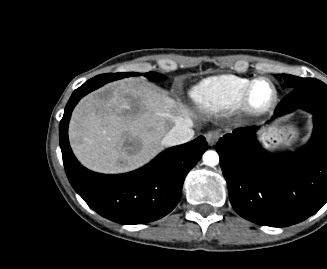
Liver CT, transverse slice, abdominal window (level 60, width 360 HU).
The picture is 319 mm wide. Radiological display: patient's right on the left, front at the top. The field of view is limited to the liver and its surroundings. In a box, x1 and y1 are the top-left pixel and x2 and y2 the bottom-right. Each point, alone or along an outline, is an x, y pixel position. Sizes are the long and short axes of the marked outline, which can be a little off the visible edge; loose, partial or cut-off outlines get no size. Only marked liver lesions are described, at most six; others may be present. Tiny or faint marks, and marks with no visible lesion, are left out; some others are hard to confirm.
FINDINGS: This slice shows five marked areas, which belong to three liver lesions. (1a) Hypoattenuating part mainly in the right lobe, at (126, 100). (1b) 26 by 23 mm round hypoattenuating part in the right hepatic lobe, within x1=119 y1=131 x2=142 y2=156. (1c) 13 by 11 mm hypoattenuating part in the right liver lobe, within x1=116 y1=157 x2=128 y2=167. (2) Hypoattenuating focal lesion in the liver, at (175, 111). (3) 7 mm hypoattenuating focal lesion in the liver, within x1=167 y1=121 x2=173 y2=127. Part 1a measures about 80 HU against about 100 HU in the liver around it.
Impression: Multiple liver lesions. All are hypoattenuating to the liver.